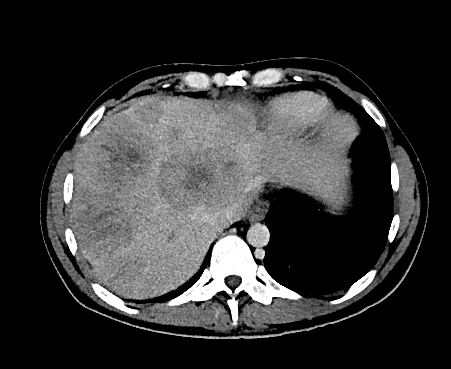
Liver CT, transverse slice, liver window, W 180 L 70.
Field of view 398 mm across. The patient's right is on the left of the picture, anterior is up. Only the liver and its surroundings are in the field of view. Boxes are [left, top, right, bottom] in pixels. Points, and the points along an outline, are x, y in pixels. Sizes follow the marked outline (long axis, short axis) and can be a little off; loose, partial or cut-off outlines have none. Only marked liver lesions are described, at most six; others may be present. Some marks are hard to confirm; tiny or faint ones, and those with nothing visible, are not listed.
{"findings": "This slice shows at least two marked areas that join into one lesion outside it. (1a) Slightly hypoattenuating part, 16.0 x 9.9 cm overall, in the liver, outline 148,101 156,101 161,107 157,121 161,129 162,162 186,151 221,147 239,159 242,174 229,204 211,209 202,206 180,209 161,194 158,173 128,242 115,249 95,252 82,245 74,230 82,159 110,119. (1b) Slightly hypoattenuating part, 1.0 x 0.9 cm, in the liver, within [172, 128, 181, 138].", "appearance": "Part 1a measures about 70 HU against about 85 HU in the liver around it. It could be a cluster of lesions or two adjacent lesions that have merged."}